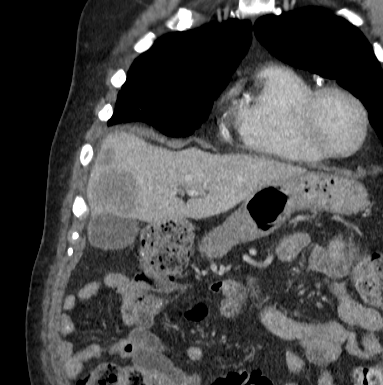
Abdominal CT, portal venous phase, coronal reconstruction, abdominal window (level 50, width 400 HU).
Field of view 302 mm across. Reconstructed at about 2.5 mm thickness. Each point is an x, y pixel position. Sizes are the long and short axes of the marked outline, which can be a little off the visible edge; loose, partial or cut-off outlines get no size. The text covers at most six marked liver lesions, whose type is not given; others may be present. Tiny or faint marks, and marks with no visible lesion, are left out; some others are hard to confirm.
Findings: There is a hypoattenuating, poorly enhancing lesion in the right liver lobe, measuring about 55 x 38 mm. Its attenuation is about 55 HU; the adjacent liver is about 95 HU.
Conclusion: Hypoattenuating, poorly enhancing lesion in the right liver lobe, up to 5.5 cm here.